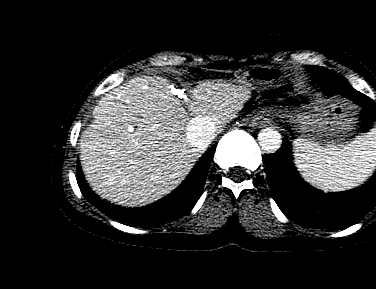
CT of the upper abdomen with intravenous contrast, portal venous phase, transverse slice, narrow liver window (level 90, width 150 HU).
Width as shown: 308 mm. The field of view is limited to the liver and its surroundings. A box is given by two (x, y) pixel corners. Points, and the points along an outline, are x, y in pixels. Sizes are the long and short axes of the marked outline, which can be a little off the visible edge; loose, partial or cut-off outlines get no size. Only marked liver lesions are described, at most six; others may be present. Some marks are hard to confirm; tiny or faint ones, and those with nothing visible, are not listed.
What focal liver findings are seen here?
This slice shows a hypoattenuating focal lesion in the right liver lobe.
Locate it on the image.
Position: (87, 118).